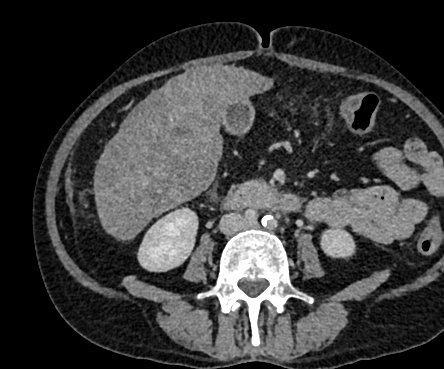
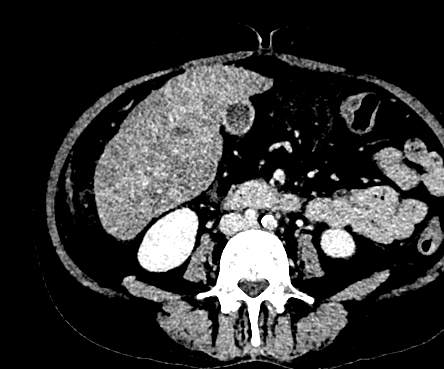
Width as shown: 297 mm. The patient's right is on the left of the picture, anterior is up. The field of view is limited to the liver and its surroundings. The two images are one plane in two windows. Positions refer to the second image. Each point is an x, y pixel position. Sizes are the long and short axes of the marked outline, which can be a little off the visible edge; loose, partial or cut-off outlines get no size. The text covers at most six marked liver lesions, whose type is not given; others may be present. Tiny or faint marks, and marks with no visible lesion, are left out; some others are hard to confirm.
CT of the upper abdomen, axial slice, soft-tissue window, then liver window.
FINDINGS: There is an ovoid hypoattenuating lesion in the liver, measuring about 10 by 7 mm. It is hypoattenuating to the liver parenchyma by about 35 HU (20 versus 55 HU). It lies at (179, 131).
Conclusion: Ovoid hypoattenuating lesion, 1.0 cm, in the liver.